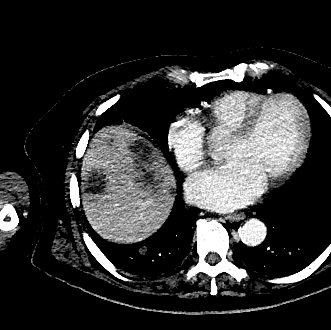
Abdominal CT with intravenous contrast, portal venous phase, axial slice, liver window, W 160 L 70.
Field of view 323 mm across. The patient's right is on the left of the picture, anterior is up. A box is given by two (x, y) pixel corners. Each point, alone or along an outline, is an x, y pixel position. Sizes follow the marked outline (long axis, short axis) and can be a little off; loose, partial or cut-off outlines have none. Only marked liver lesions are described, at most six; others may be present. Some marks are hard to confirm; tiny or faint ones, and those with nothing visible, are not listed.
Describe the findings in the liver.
This slice shows three marked liver lesions. (1) 5.7 x 3.0 cm poorly enhancing, hypoattenuating lesion mainly in the right lobe, within (129, 139)-(162, 194). (2) Round hypoattenuating lesion, 2.6 x 2.5 cm, in the right liver lobe, within (83, 170)-(107, 194). (3) Hypoattenuating lesion, in the right lobe, at (111, 142). This slice passes near its lower end.
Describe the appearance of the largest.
Lesion 1 is hypoattenuating to the liver parenchyma by about 40 HU (35 versus 75 HU).